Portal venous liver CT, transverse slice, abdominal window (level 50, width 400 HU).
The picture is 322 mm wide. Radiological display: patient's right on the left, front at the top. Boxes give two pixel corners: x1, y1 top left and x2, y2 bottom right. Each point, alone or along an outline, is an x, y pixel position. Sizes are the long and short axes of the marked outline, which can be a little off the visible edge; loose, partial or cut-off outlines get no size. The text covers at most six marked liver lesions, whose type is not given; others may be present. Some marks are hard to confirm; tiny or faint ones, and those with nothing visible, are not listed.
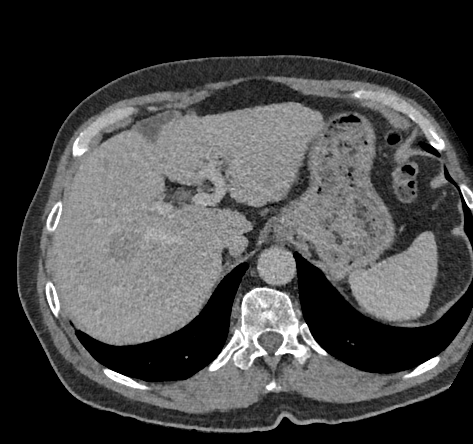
Findings: Two marked liver lesions are seen on this slice. (1) Rounded hypoattenuating lesion, 2.3 x 2.0 cm, in the right lobe, within x1=108 y1=232 x2=138 y2=261. (2) Hypoattenuating focal lesion, 0.6 cm, in the right liver lobe, anteriorly, within x1=102 y1=159 x2=108 y2=167. Lesion 2 is too small to characterize. Lesion 1 is hypoattenuating to the liver parenchyma by about 25 HU (60 versus 85 HU).
Conclusion: Two liver lesions in the right lobe, the largest 2.3 cm on this slice.